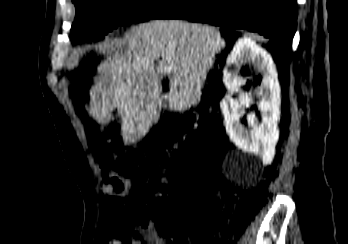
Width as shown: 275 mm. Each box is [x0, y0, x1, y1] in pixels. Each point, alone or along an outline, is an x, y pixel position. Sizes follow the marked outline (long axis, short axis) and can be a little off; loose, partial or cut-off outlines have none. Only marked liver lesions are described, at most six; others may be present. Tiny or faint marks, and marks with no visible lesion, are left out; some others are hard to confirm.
Portal venous abdominal CT, sagittal reformat, narrow liver window (level 80, width 180 HU).
FINDINGS: This plane shows a mildly hypoattenuating lesion in the liver. It measures about 85 HU against about 95 HU in the liver around it. Location on the image: (144, 89).
Conclusion: Mildly hypoattenuating lesion in the liver on this plane.